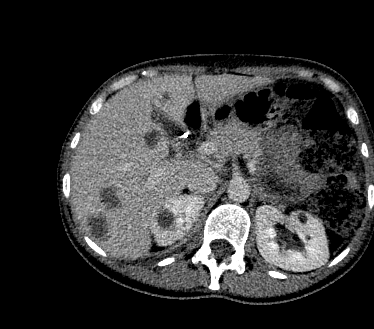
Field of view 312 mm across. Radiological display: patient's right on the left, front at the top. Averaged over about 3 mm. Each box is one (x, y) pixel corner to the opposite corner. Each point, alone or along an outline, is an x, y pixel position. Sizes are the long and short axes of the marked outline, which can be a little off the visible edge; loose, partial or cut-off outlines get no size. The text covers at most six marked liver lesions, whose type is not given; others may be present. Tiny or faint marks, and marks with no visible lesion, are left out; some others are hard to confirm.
CT of the upper abdomen, axial slice, liver window.
{"findings": "This slice shows four marked liver lesions. (1) 2.4 x 1.8 cm hypoattenuating lesion in the right liver lobe, posteriorly, within (87, 213) to (108, 240). (2) Hypoattenuating lesion, 2.1 x 1.7 cm, in the right lobe, within (99, 186) to (120, 209). (3) 1.6 x 1.4 cm rounded hypoattenuating lesion in the liver, within (143, 130) to (161, 148). (4) Hypoattenuating lesion, in the liver, at (166, 99).", "appearance": "Lesion 1's attenuation is about 40 HU; the adjacent liver is about 85 HU.", "impression": "Multiple liver lesions, up to 2.4 cm here. All are hypoattenuating to the liver."}